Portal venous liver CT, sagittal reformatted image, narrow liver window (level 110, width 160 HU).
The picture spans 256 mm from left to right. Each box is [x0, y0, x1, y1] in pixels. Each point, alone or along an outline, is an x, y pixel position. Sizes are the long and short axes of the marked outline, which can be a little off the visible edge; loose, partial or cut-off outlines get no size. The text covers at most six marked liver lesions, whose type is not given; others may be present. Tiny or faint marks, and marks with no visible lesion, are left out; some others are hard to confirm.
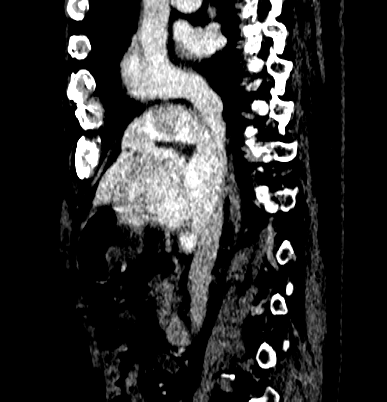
On this image: This plane shows a large lobulated lesion with heterogeneous contrast enhancement in the liver. Its values run from about 85 to 190 HU. Its outline is notched, as when neighboring lesions touch. It lies at (165, 158).
Conclusion: Large lobulated lesion with heterogeneous contrast enhancement in the liver.